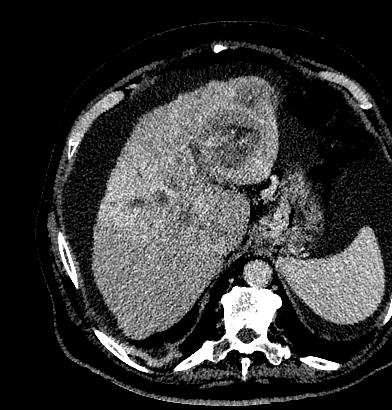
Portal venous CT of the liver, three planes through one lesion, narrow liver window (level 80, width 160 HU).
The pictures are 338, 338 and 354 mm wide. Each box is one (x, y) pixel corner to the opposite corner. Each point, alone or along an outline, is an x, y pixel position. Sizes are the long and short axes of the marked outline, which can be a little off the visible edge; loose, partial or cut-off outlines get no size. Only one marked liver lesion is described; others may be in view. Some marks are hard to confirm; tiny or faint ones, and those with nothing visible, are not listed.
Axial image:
There is a large hypoattenuating mass lesion in the left hepatic lobe. It is hypoattenuating to the liver parenchyma by about 20 HU (65 versus 85 HU). Position: (232, 139).
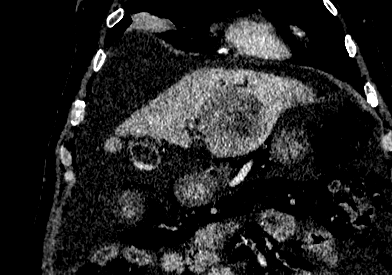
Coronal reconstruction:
Position: (232, 115).
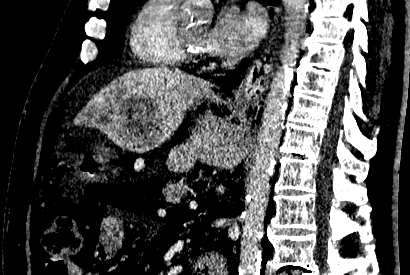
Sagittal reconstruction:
It lies at (137, 117).
Conclusion: Large hypoattenuating mass lesion in the left hepatic lobe.